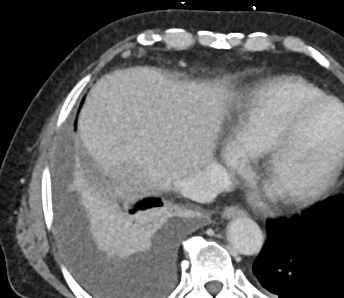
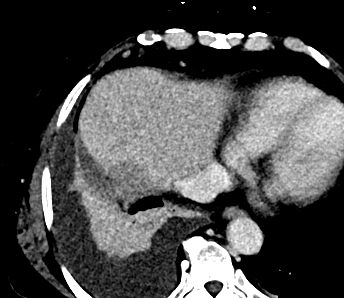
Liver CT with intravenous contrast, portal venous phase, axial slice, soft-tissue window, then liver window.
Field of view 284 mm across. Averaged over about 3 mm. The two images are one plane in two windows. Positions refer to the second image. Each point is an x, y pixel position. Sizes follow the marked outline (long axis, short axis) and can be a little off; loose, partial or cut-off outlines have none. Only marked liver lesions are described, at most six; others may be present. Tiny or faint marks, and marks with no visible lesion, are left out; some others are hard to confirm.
On this image: There is a hypoattenuating lesion mainly in the right lobe. This slice passes near its upper end. It measures about 70 HU against about 100 HU in the liver around it. Location on the image: (125, 182).
IMPRESSION: Hypoattenuating lesion mainly in the right lobe.